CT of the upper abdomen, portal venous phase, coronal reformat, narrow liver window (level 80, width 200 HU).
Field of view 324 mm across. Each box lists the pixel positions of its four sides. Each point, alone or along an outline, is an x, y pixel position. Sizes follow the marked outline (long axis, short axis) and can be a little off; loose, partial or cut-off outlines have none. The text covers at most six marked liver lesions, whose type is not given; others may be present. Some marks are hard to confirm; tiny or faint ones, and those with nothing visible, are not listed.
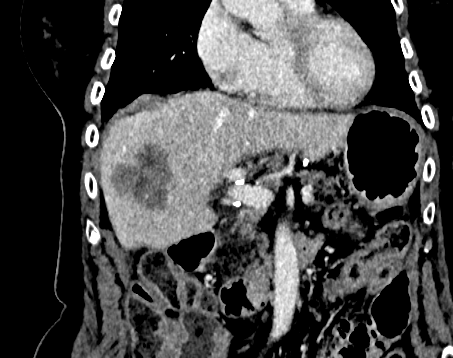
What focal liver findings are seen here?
There is a hypoattenuating mass in the right hepatic lobe, measuring about 48 by 44 mm.
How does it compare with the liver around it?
It measures about 60 HU against about 110 HU in the liver around it.
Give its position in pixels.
Location on the image: left=111, top=144, right=172, bottom=209.